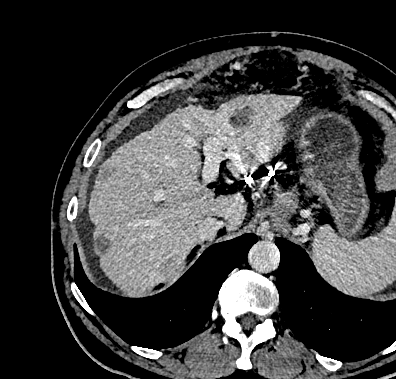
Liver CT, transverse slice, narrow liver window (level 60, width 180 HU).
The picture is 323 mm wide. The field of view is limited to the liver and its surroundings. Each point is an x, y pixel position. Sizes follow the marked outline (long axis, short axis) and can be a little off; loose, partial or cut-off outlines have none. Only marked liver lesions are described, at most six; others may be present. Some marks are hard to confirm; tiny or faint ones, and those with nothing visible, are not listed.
Findings: This slice shows at least two marked liver lesions. (1) 21 x 17 mm hypoattenuating focal lesion in the liver, at (240, 119). (2) Round hypoattenuating lesion, 14 x 13 mm, in the liver, at (102, 244). Lesion 1's attenuation is about 40 HU; the adjacent liver is about 85 HU.
IMPRESSION: Multiple liver lesions, up to 2.1 cm here.